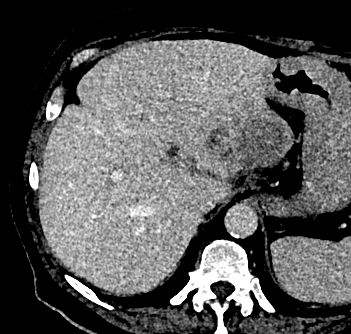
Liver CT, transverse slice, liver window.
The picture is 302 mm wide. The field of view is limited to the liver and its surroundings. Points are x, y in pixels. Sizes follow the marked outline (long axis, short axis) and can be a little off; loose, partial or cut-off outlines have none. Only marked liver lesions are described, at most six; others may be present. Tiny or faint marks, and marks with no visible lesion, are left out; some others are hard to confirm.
Description: Two marked liver lesions are seen on this slice. (1) Large hypoattenuating lesion in the left liver lobe, subcapsular, at (247, 141). (2) Lobulated hypoattenuating lesion in the liver, at (174, 157). Lesion 1's attenuation is about 75 HU; the adjacent liver is about 100 HU.
Summary: Two liver lesions on this slice.